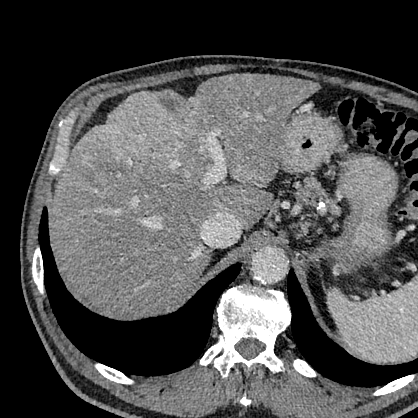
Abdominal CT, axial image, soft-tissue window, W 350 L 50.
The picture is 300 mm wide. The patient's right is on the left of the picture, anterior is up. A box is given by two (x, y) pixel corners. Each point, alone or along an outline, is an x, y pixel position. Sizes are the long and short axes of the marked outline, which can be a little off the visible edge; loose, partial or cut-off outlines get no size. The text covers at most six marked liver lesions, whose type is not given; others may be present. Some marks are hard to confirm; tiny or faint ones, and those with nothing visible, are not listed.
A hypoattenuating focal lesion is seen in the liver. This slice passes near its upper end. It is hypoattenuating to the liver parenchyma by about 50 HU (25 versus 75 HU). Position: (169, 103).